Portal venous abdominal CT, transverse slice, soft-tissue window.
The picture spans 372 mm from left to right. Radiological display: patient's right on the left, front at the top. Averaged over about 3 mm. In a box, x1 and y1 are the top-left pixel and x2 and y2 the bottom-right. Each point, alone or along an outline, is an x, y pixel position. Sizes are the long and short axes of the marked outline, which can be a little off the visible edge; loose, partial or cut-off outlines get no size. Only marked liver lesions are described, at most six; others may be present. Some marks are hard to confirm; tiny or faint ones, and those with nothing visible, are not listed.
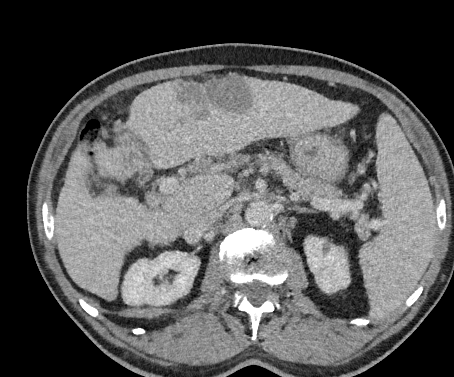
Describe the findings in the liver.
This slice shows two marked areas that join into one lesion outside it. (1a) Poorly enhancing, hypoattenuating part, 64 x 35 mm overall, mostly in the left hepatic lobe, subcapsular, within x1=176 y1=75 x2=251 y2=119. (1b) Hypoattenuating part in the right lobe, at (132, 153).
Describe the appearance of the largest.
Part 1a is hypoattenuating to the liver parenchyma by about 55 HU (50 versus 105 HU). It may consist of adjoining lesions.